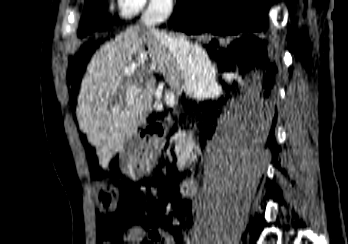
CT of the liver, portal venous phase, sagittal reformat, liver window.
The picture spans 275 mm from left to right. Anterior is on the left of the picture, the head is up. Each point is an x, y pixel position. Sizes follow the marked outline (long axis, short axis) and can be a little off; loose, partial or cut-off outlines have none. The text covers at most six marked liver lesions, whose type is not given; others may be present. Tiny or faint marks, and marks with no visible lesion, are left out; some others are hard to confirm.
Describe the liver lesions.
This plane shows two marked liver lesions. (1) Hypoattenuating lesion, in the liver, at (142, 78). Only its margin lies in this plane. (2) Hypoattenuating lesion in the liver, at (119, 101).
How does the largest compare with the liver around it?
Lesion 1's attenuation is about 65 HU; the adjacent liver is about 95 HU.